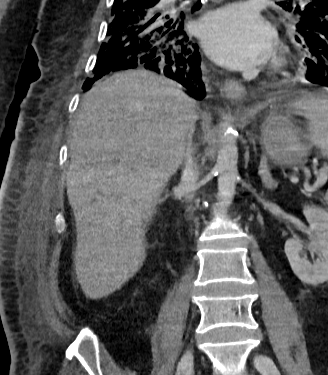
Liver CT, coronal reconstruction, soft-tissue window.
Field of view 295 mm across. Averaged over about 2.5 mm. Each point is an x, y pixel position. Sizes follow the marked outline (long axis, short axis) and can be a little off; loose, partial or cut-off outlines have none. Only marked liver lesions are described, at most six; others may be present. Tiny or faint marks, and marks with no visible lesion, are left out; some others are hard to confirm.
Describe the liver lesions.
No marked lesion here.